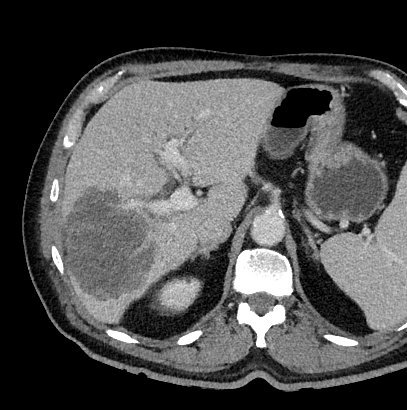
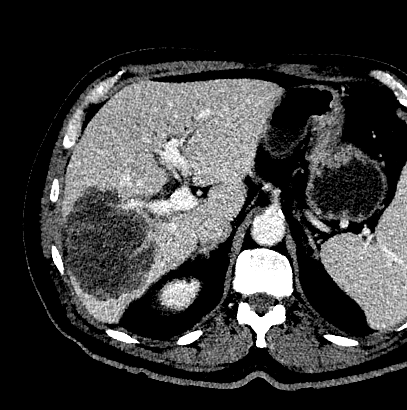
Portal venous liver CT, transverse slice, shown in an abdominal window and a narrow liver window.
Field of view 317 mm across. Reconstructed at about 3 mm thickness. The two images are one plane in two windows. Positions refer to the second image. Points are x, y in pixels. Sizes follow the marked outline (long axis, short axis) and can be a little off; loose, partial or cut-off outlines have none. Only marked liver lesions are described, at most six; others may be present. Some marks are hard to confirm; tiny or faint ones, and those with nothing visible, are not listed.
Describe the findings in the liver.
A hypoattenuating mass lesion is seen in the right hepatic lobe; it measures about 8.9 x 7.2 cm on this slice.
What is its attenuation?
Its attenuation is about 30 HU; the adjacent liver is about 90 HU. Its margin is well defined.